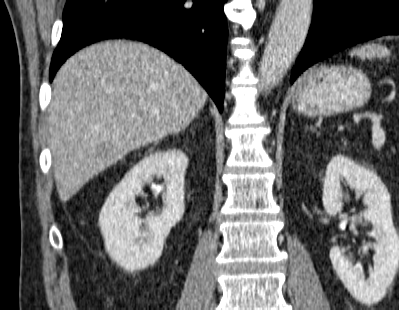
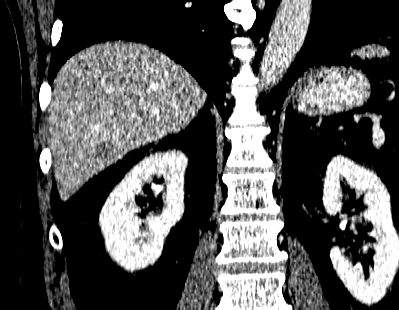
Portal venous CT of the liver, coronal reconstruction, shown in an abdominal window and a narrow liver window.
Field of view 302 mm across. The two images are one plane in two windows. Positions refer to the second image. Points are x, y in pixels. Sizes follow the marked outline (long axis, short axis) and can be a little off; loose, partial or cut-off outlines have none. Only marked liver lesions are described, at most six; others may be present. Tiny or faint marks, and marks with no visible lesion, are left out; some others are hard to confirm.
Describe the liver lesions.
There is a round hypoattenuating lesion in the right liver lobe, measuring about 18 x 16 mm.
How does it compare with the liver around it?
It is hypoattenuating to the liver parenchyma by about 25 HU (70 versus 95 HU).
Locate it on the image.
Location on the image: (106, 150).